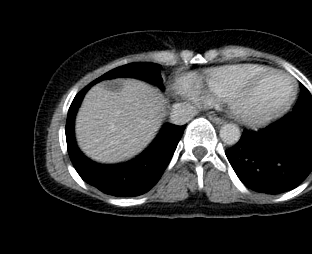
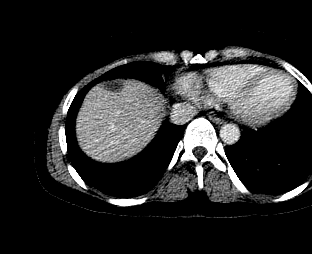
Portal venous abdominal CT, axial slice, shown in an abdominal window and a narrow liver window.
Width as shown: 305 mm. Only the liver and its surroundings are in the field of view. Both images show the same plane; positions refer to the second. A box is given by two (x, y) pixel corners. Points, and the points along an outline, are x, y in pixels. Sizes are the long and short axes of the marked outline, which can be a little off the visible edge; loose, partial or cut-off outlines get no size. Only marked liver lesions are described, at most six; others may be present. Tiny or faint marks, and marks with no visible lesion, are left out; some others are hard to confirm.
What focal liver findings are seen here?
Ovoid poorly enhancing, hypoattenuating lesion in the right liver lobe, toward the front, about 20 x 13 mm.
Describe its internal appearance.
Its attenuation is about 35 HU; the adjacent liver is about 95 HU.
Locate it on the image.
Outline: (113, 79) (118, 79) (122, 82) (123, 86) (121, 90) (110, 91) (104, 87) (104, 85) (107, 81).